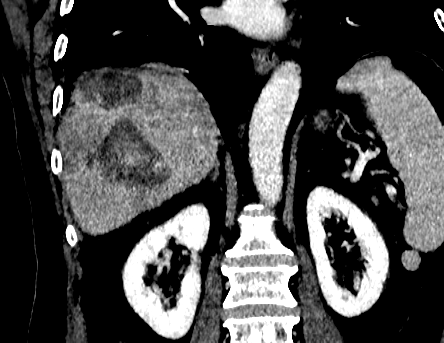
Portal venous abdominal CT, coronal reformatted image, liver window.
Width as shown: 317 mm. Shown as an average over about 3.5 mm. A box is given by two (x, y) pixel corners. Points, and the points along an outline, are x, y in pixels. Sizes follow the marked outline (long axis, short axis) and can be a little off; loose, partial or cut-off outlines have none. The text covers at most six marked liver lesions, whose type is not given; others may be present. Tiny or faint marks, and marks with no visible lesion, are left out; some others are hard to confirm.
Description: Two marked liver lesions are seen on this plane. (1) 6.2 x 4.5 cm poorly enhancing, hypoattenuating lesion in the right lobe, outline (121, 119) (130, 119) (159, 152) (161, 163) (168, 169) (169, 172) (169, 177) (163, 184) (154, 186) (153, 188) (145, 189) (138, 188) (137, 186) (128, 186) (123, 182) (116, 181) (115, 179) (108, 177) (98, 165) (88, 165) (86, 163) (86, 155) (96, 149) (111, 127). (2) Oval poorly enhancing, hypoattenuating mass, 4.8 x 3.0 cm, in the right lobe, outline (112, 67) (132, 70) (137, 74) (141, 81) (141, 93) (137, 100) (133, 103) (108, 108) (104, 107) (99, 100) (84, 100) (75, 86) (77, 78) (86, 71) (105, 70) (111, 69). Lesion 1 is hypoattenuating to the liver parenchyma by about 40 HU (45 versus 85 HU).
Impression: Two liver lesions in the right lobe, the largest 6.2 cm on this plane.